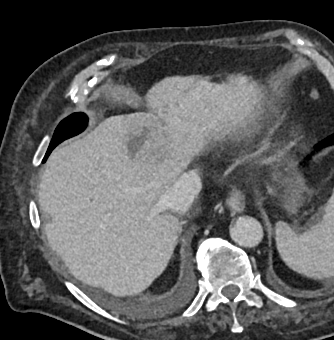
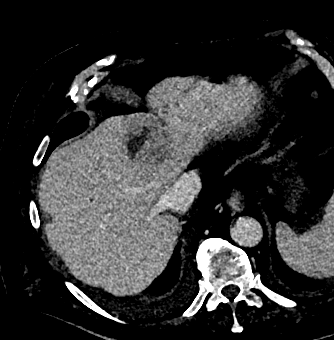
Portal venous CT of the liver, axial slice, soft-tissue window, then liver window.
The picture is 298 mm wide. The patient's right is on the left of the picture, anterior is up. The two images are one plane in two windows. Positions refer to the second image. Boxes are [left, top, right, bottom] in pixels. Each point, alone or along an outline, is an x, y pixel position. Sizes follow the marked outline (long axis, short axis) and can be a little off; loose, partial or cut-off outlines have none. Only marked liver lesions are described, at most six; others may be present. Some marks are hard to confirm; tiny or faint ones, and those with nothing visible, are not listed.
On this image: Hypoattenuating lesion in the liver. This slice passes near its upper end. Its attenuation is about 75 HU; the adjacent liver is about 100 HU. It is partially enhancing, ranging from about 30 to 95 HU. Position: (152, 144).
IMPRESSION: Hypoattenuating lesion in the liver on this slice.